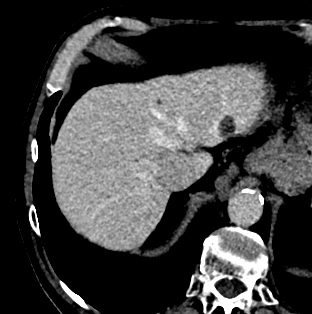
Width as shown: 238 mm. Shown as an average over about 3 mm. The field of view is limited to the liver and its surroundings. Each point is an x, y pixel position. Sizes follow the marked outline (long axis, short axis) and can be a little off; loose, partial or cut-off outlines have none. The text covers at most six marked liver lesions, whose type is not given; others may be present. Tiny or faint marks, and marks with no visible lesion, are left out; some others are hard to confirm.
CT of the upper abdomen, portal venous phase, axial slice, liver window, W 180 L 90.
{"findings": "Two marked liver lesions are seen on this slice. (1) 16 x 13 mm hypoattenuating, poorly enhancing lesion in the left lobe, at (227, 127). (2) 5 mm hypoattenuating lesion in the liver, at (159, 102). Lesion 2 is too small to characterize.", "appearance": "Lesion 1 measures about 40 HU against about 115 HU in the liver around it.", "impression": "Multiple liver lesions, up to 1.6 cm here."}